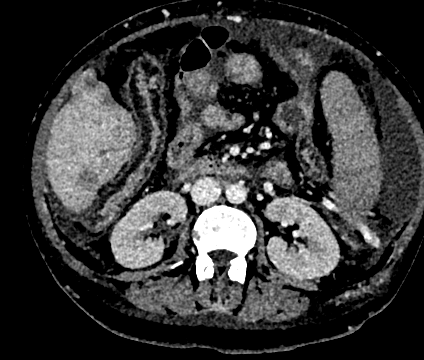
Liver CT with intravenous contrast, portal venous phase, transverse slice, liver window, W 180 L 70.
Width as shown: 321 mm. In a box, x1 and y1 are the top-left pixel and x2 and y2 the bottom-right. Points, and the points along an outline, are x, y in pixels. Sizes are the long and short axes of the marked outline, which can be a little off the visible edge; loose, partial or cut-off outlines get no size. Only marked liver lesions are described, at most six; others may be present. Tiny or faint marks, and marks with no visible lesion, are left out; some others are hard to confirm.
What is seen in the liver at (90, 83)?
Hypoattenuating focal lesion in the right hepatic lobe, anteriorly. This slice passes near its lower end. It measures about 40 HU against about 85 HU in the liver around it.
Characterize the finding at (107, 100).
Ovoid hypoattenuating, poorly enhancing lesion in the right hepatic lobe, toward the front, abutting the liver capsule. It is larger on the slices above. It is hypoattenuating to the liver parenchyma by about 40 HU (50 versus 90 HU).
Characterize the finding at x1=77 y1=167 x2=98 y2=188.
Rounded hypoattenuating lesion in the right lobe, about 1.7 x 1.7 cm. It is hypoattenuating to the liver parenchyma by about 35 HU (60 versus 95 HU).